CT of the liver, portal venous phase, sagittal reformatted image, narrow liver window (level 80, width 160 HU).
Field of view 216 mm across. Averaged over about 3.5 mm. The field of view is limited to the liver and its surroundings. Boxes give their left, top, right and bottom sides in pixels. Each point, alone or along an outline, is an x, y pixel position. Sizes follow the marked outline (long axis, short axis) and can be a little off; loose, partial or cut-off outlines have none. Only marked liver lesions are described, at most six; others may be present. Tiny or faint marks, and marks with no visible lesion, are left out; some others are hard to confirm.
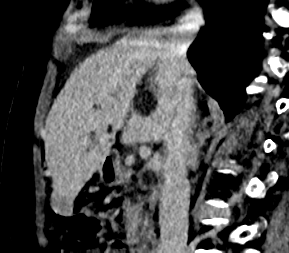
- Findings: Three focal liver lesions are marked on this plane. (1) Hypoattenuating lesion, in the liver, at (145, 101). (2) 6 mm hypoattenuating lesion in the liver, within left=107, top=126, right=112, bottom=133. (3) Hypoattenuating lesion, 3 mm, in the left hepatic lobe, within left=94, top=104, right=97, bottom=107. Lesions 2 and 3 are too small to characterize.
- Appearance: Lesion 1 measures about 15 HU against about 100 HU in the liver around it. Its margin is well defined.
- Impression: Three liver lesions on this plane. All are hypoattenuating to the liver.